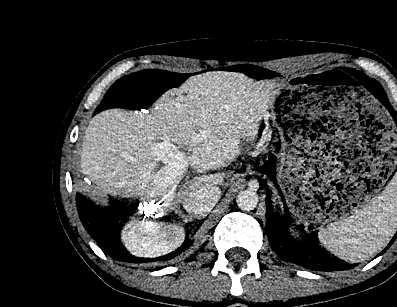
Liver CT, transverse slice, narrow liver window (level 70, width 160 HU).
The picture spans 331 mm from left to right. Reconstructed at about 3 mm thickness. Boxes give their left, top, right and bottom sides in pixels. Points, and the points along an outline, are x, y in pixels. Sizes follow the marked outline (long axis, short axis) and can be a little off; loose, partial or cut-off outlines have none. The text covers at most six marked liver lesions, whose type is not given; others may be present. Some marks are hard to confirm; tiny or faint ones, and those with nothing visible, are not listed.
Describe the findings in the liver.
There is a hypoattenuating focal lesion in the liver.
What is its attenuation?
Its attenuation is about 45 HU; the adjacent liver is about 95 HU.
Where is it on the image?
Position: (245, 144).